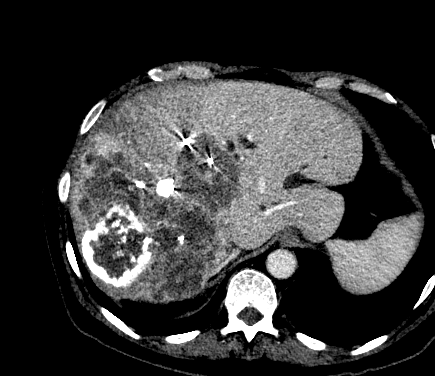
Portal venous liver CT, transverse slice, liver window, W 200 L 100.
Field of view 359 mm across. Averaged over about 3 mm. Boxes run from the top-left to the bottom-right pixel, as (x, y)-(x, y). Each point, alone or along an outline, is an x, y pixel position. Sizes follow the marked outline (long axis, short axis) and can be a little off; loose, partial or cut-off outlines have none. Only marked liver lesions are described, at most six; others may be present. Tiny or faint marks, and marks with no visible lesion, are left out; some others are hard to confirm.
A lobulated heterogeneous lesion is seen mainly in the right lobe, abutting the liver capsule; it measures about 152 by 150 mm overall on this slice. It may consist of adjoining lesions. A markedly hyperattenuating focus of over 500 HU lies within it at (87, 252). Position: (72, 136)-(240, 301).